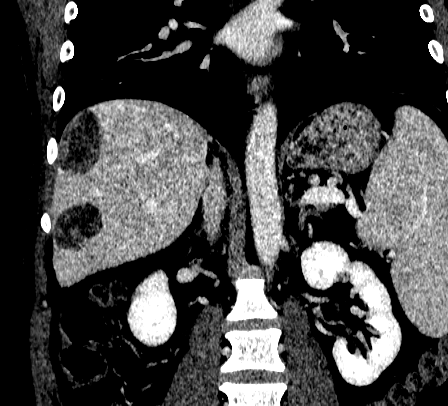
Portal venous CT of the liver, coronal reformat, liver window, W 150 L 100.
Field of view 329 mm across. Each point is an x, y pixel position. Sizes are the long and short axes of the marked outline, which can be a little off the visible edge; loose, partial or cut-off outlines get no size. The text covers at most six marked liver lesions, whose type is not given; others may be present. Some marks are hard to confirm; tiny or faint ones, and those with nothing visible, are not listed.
On this image: This plane shows two marked liver lesions. (1) Ovoid poorly enhancing, hypoattenuating mass in the right hepatic lobe, at (80, 142). This plane passes near its edge. (2) 4.0 x 2.7 cm oval hypoattenuating mass lesion in the right lobe, at (76, 225). Lesion 1 is hypoattenuating to the liver parenchyma by about 70 HU (45 versus 115 HU).
Impression: Multiple liver lesions in the right lobe.